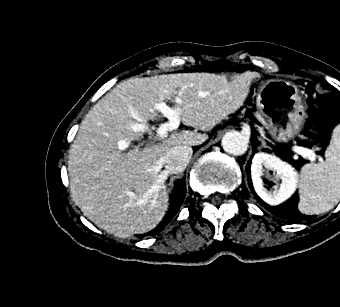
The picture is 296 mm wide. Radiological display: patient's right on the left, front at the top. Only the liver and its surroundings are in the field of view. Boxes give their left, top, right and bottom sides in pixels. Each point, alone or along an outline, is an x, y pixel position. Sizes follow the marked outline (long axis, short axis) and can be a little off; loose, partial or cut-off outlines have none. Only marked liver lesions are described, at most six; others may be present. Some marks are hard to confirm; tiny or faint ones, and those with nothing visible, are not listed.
Liver CT, portal venous phase, axial image, liver window, W 160 L 90.
FINDINGS: A hypoattenuating lesion is seen in the left liver lobe; it measures about 7 mm on this slice. Position: left=226, top=74, right=232, bottom=81.
Impression: Hypoattenuating lesion in the left liver lobe, 7 mm on this slice.